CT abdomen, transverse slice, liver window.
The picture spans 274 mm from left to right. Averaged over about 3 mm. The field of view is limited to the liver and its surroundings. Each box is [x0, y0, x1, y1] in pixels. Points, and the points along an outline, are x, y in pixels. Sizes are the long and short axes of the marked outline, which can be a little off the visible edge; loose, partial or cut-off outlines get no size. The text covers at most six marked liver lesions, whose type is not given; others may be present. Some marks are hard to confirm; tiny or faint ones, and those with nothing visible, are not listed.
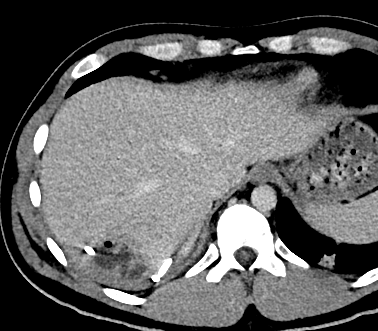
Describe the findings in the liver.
This slice shows a hypoattenuating lesion in the right lobe, toward the back.
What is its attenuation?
Its attenuation is about 40 HU; the adjacent liver is about 80 HU. It is heterogeneous, ranging from about 15 to 70 HU.
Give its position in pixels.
Location on the image: (122, 264).